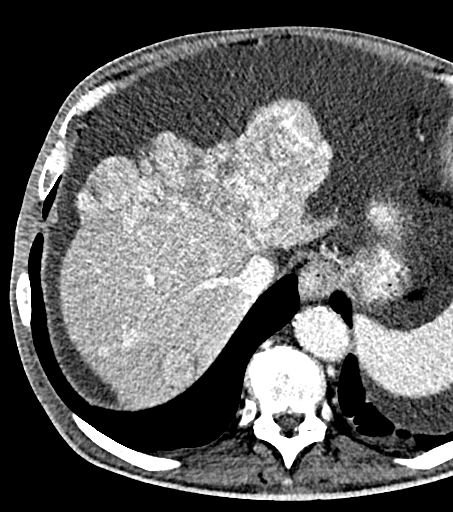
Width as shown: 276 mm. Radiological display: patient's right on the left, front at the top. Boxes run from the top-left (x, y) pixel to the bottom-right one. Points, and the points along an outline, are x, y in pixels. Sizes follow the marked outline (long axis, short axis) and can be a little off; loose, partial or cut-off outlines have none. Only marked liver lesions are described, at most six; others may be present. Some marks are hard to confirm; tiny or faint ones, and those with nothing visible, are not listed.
CT of the liver, portal venous phase, axial image, narrow liver window (level 50, width 150 HU).
On this image: Three focal liver lesions are marked on this slice. (1) Large heterogeneously enhancing mass lesion in the liver, at (282, 153). (2) 2.5 x 2.2 cm rounded almost isoattenuating lesion in the right liver lobe, toward the back, abutting the liver capsule, within (160, 348) to (195, 387). (3) Hyperattenuating focal lesion, 1.1 x 1.0 cm, in the right liver lobe, within (122, 331) to (138, 347). Lesion 1 ranges from about 55 to 115 HU. It could be a cluster of lesions or two adjacent lesions that have merged.
IMPRESSION: Three liver lesions in both lobes on this slice.